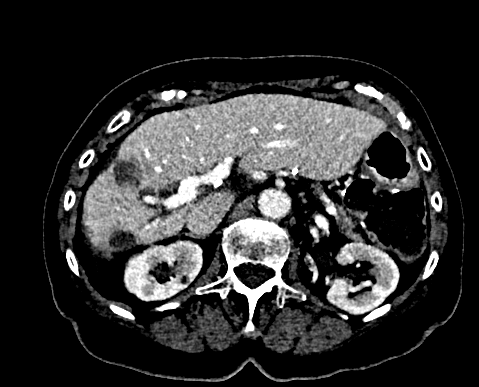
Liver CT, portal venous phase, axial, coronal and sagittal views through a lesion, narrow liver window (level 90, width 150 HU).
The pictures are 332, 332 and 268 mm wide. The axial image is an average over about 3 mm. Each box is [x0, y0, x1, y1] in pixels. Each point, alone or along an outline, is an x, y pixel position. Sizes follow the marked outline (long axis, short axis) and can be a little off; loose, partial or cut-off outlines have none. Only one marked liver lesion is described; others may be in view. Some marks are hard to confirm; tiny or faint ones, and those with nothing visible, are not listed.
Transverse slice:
This slice shows an oval hypoattenuating, poorly enhancing lesion in the right liver lobe, posteriorly, about 1.8 x 1.4 cm. It measures about 35 HU against about 110 HU in the liver around it. Location on the image: [109, 230, 134, 249].
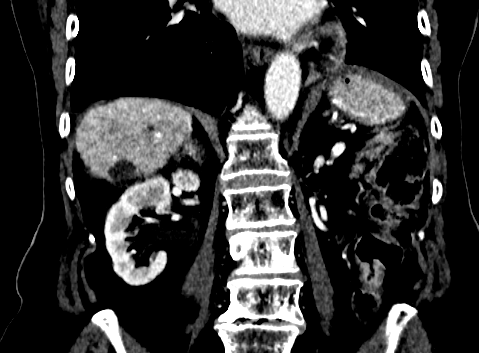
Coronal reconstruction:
1.9 x 1.4 cm. Location on the image: [108, 159, 134, 179].
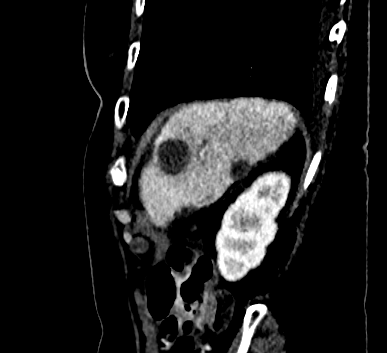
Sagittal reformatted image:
1.6 x 1.4 cm. It lies within [231, 159, 249, 179].
Summary: The lesion spans 19 mm transverse, 14 mm anteroposterior and 15 mm craniocaudal, volume about 1.9 mL.